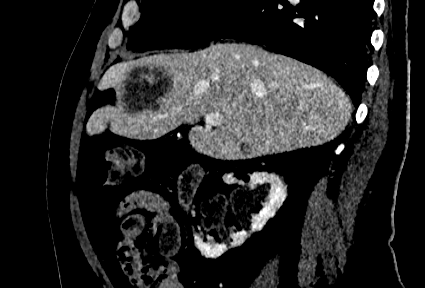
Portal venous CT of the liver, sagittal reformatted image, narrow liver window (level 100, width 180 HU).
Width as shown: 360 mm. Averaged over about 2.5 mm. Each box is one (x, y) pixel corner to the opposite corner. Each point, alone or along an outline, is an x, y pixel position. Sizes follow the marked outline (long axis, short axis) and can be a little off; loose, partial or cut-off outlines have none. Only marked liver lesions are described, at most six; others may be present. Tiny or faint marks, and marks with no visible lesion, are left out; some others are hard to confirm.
- Findings: Two marked liver lesions are seen on this plane. (1) Hypoattenuating, poorly enhancing lesion, 49 x 38 mm, in the liver, outline 147,64 162,66 169,74 171,84 167,92 160,99 157,110 155,111 145,110 135,113 128,112 125,110 122,102 122,88 123,81 126,77 126,73 133,66. (2) Hypoattenuating lesion, 11 x 9 mm, in the right lobe, outline 241,143 245,143 249,146 250,150 248,154 245,155 240,150.
- Appearance: Lesion 1's attenuation is about 40 HU; the adjacent liver is about 105 HU.
- Impression: Two liver lesions, the largest 4.9 cm on this plane.